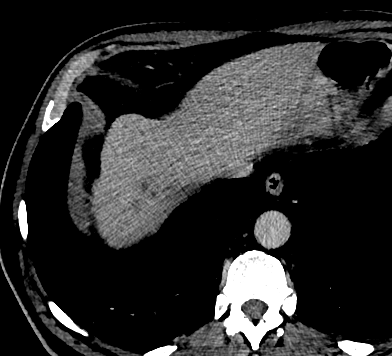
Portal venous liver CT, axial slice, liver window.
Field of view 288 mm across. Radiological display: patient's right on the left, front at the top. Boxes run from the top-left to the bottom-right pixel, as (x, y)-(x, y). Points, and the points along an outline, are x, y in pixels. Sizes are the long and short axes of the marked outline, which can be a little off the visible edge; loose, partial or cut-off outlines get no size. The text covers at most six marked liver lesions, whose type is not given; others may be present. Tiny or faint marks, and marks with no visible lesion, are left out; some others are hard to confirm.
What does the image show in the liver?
There is a hypoattenuating focal lesion in the right liver lobe. This slice passes near its upper end.
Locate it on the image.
Location on the image: (145, 187).